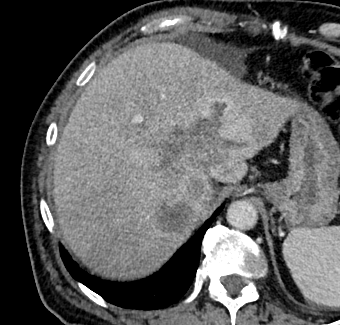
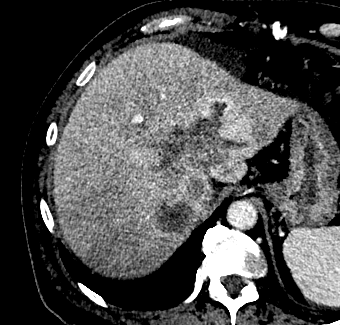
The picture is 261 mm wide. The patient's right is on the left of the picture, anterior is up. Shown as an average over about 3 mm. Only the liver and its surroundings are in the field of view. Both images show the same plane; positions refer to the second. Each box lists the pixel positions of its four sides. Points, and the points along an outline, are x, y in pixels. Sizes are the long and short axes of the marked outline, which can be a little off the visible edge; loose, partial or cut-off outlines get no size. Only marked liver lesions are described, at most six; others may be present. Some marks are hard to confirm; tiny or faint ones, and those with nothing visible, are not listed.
Portal venous abdominal CT, axial slice, shown in an abdominal window and a narrow liver window.
- Findings: This slice shows four marked areas, which belong to three liver lesions. (1a) Large hypoattenuating part in the liver, at (201, 144). (1b) Round hypoattenuating, poorly enhancing part, 32 x 27 mm, mainly in the right lobe, within left=154, top=199, right=194, bottom=233. (2) Round hypoattenuating lesion, 16 x 14 mm, in the liver, within left=187, top=179, right=204, bottom=198. (3) Hypoattenuating focal lesion in the left hepatic lobe, at (261, 132).
- Appearance: Part 1a is hypoattenuating to the liver parenchyma by about 40 HU (65 versus 105 HU). It enhances only in part, measuring from about 30 to 95 HU. Its outline is notched, as when neighboring lesions touch.
- Impression: Multiple liver lesions in both lobes. All are hypoattenuating to the liver.